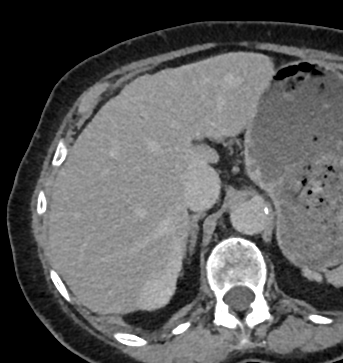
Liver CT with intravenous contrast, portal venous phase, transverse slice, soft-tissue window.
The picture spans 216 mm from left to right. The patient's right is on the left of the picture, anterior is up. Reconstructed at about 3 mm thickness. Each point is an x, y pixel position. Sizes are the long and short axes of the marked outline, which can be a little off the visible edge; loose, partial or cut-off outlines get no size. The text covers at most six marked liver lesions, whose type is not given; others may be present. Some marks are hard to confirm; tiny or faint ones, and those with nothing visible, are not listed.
{"findings": "Ovoid hyperattenuating lesion in the right hepatic lobe, toward the back, about 25 by 18 mm.", "appearance": "Its attenuation is about 110 HU; the adjacent liver is about 75 HU.", "impression": "Ovoid hyperattenuating lesion in the right hepatic lobe, up to 2.5 cm here."}